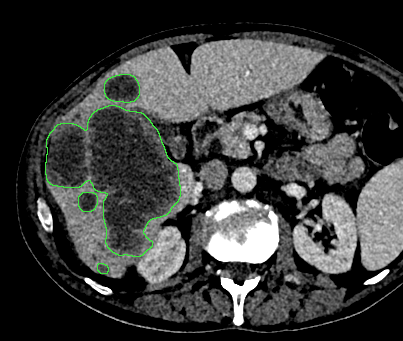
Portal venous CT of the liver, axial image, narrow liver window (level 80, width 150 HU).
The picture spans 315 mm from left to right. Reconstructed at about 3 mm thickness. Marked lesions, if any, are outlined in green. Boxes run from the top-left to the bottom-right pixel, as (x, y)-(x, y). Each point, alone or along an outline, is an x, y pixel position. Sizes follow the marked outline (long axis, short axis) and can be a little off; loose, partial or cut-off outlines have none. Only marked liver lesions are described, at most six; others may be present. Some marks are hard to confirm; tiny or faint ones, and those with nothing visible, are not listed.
FINDINGS: This slice shows four marked areas, which belong to three liver lesions. (1a) Hypoattenuating, poorly enhancing part mostly in the right hepatic lobe, 120 x 91 mm overall, at (121, 153). (2) Hypoattenuating lesion, 27 x 21 mm, mostly in the right hepatic lobe, at (125, 88). (1b) 16 x 15 mm hypoattenuating part in the right lobe, at (87, 201). (3) Hypoattenuating focal lesion, 9 x 6 mm, in the right hepatic lobe, toward the back, at (102, 268). Lesion 3 is too small to characterize. Part 1a's attenuation is about 35 HU; the adjacent liver is about 80 HU. It could be a cluster of lesions or two adjacent lesions that have merged.
IMPRESSION: Multiple liver lesions in the right lobe, up to 12.0 cm here. All are hypoattenuating to the liver.